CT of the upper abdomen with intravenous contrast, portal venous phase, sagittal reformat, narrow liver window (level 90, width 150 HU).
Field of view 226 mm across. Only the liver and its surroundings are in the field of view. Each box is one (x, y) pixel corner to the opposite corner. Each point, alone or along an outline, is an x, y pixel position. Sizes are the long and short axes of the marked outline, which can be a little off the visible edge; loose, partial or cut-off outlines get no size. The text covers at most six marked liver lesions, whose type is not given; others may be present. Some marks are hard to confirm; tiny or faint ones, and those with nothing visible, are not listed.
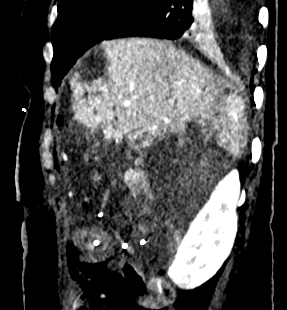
This plane shows two marked liver lesions. (1) Large hypoattenuating lesion, in the right lobe, at (176, 176). (2) 29 by 23 mm hypoattenuating, poorly enhancing lesion in the right lobe, toward the front, subcapsular, outline 96,47 101,47 104,49 107,56 108,65 106,67 105,75 103,78 87,80 82,78 79,74 77,66 82,58 93,48.